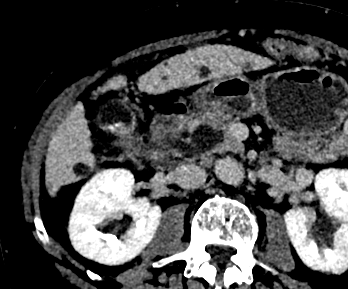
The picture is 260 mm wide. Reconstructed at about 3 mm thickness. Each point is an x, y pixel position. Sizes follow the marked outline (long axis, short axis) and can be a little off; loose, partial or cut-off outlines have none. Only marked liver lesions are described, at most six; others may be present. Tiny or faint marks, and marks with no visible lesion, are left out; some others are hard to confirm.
Abdominal CT, portal venous phase, axial image, narrow liver window (level 80, width 160 HU).
FINDINGS: Four marked liver lesions are seen on this slice. (1) Hypoattenuating lesion, 12 by 10 mm, in the right lobe, at (80, 169). (2) Round hypoattenuating lesion, 10 by 9 mm, in the left hepatic lobe, at (204, 72). (3) Hypoattenuating lesion, 7 mm, in the left liver lobe, at (247, 66). (4) 4 mm hypoattenuating lesion in the liver, at (164, 78). Lesion 4 is too small to characterize. Lesion 1 measures about 10 HU against about 95 HU in the liver around it. Its margin is well defined.
Summary: Four liver lesions in both lobes, the largest 1.2 cm on this slice. All are hypoattenuating to the liver.